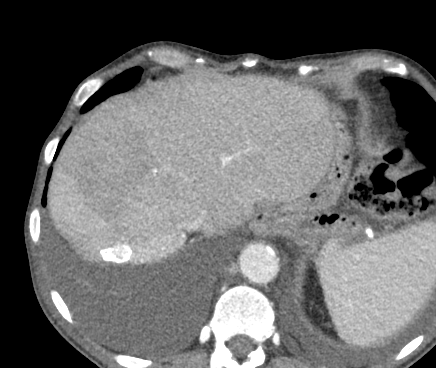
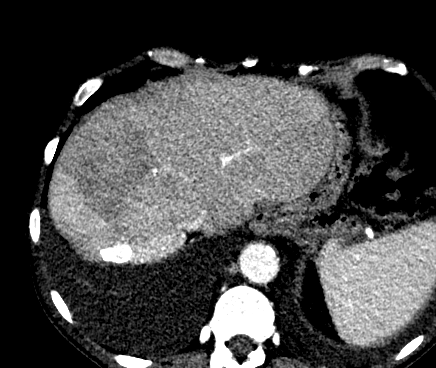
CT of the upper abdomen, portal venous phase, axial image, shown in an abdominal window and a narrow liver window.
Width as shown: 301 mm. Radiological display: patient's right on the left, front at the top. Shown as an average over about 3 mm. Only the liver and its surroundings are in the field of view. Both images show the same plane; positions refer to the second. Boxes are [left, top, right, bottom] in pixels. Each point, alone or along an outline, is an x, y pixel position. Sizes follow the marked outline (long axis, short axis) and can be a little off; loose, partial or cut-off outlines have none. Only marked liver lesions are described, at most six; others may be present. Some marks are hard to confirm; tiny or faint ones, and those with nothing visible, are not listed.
{"findings": "Two focal liver lesions are marked on this slice. (1) Large lobulated faintly hypoattenuating lesion, mostly in the right hepatic lobe, at (105, 179). (2) Hyperattenuating lesion, 17 x 8 mm, in the right lobe, outline 119,247 126,249 126,256 112,260 106,259 104,257 104,252 106,250 114,250.", "appearance": "Lesion 1's attenuation is about 85 HU; the adjacent liver is about 100 HU. It may consist of adjoining lesions.", "impression": "Two liver lesions in the right lobe on this slice."}